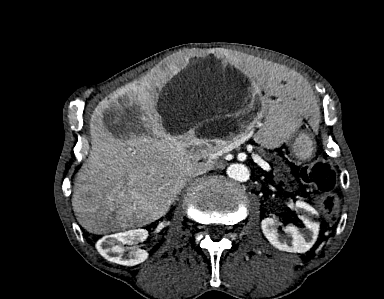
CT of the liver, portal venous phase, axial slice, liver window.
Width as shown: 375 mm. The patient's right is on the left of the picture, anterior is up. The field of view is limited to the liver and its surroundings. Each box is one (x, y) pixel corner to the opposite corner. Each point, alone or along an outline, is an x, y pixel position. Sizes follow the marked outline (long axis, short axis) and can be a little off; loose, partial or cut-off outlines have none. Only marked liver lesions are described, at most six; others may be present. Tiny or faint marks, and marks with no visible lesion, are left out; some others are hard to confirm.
Description: This slice shows at least four marked liver lesions. (1) Large hypoattenuating lesion mostly in the left hepatic lobe, at (203, 92). (2) 53 x 46 mm round hypoattenuating mass lesion mostly in the right hepatic lobe, within (102, 93) to (151, 139). (3) Mildly hypoattenuating focal lesion in the right lobe, at (89, 197). (4) Hypoattenuating lesion, in the liver, at (190, 148). Lesion 1 measures about 35 HU against about 100 HU in the liver around it. It is partially enhancing, ranging from about 25 to 95 HU.
Impression: Multiple liver lesions in both lobes. All are hypoattenuating to the liver.